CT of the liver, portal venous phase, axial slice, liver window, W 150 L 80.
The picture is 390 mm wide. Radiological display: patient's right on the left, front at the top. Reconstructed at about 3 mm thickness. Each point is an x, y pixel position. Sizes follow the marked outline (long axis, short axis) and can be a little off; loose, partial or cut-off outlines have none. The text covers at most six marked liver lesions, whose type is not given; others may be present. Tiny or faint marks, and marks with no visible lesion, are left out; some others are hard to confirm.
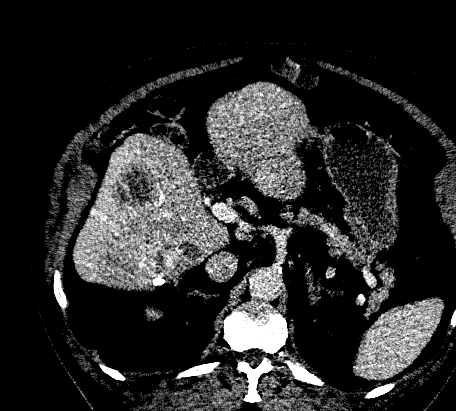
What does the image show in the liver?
Two focal liver lesions are marked on this slice. (1) 37 by 34 mm rounded hypoattenuating mass mainly in the right lobe, at (135, 187). (2) Lesion with heterogeneous enhancement, mainly in the right lobe, subcapsular, at (173, 261).
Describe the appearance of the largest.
Lesion 1 is hypoattenuating to the liver parenchyma by about 50 HU (50 versus 100 HU). It enhances only in part, measuring from about 15 to 90 HU.